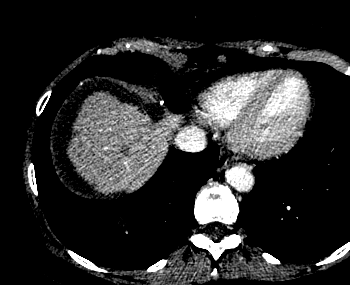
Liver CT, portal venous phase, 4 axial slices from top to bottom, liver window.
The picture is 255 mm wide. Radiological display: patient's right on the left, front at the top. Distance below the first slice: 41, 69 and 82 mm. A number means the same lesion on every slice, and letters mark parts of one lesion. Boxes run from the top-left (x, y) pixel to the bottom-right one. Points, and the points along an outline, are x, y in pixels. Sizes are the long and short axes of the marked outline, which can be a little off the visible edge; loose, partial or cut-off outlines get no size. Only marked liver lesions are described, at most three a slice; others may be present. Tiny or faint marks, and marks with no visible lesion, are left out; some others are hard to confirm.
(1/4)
(1) Hypoattenuating focal lesion in the right hepatic lobe, about 6 mm. At this size it is too small to characterize. It lies within (121, 146) to (128, 153).
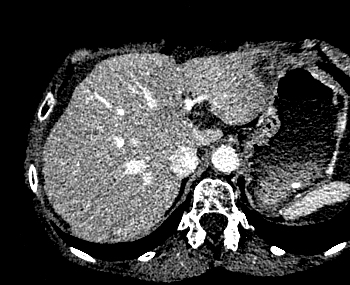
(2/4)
(2) There is a round hypoattenuating lesion in the left lobe, measuring about 24 by 21 mm. Its attenuation is about 70 HU; the adjacent liver is about 105 HU. Its bounding box is (252, 54) to (280, 84).
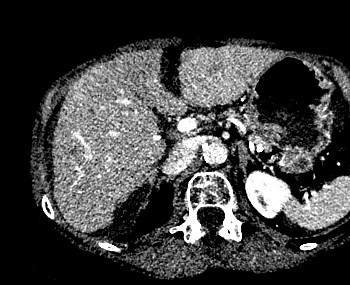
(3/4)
(3) This slice shows a hypoattenuating lesion in the right lobe. This slice passes near its upper end. It lies at (73, 152).
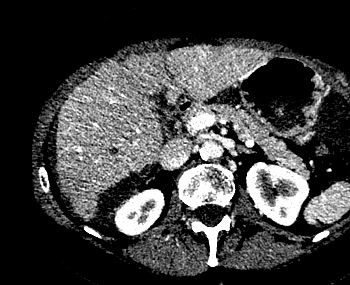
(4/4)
(4) There is a hypoattenuating focal lesion in the right lobe, measuring about 6 mm. At this size it is too small to characterize. It lies within (110, 148) to (117, 154).
Conclusion: These slices show four marked liver lesions in both lobes. The largest is 2.3 x 2.4 x 2.7 cm in extent (transverse x anteroposterior x craniocaudal), about 5.7 mL.